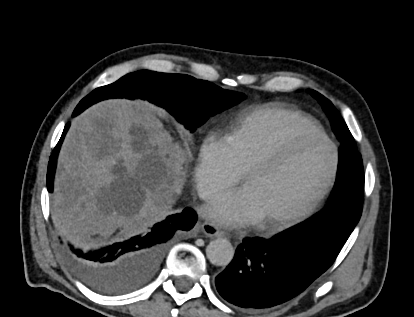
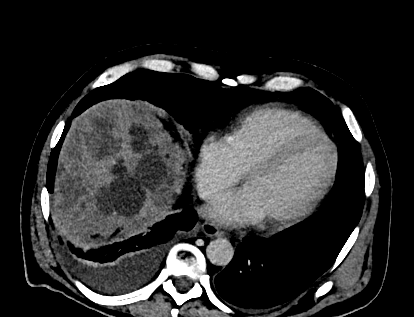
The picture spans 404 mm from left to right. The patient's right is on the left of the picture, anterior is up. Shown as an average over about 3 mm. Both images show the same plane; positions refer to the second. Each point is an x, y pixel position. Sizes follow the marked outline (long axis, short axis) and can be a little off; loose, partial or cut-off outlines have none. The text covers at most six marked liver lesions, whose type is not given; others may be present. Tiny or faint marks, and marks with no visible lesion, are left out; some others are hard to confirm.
CT of the upper abdomen with intravenous contrast, portal venous phase, axial slice, soft-tissue window, then liver window.
There are four marked areas on this slice; they are parts of two liver lesions. (1a) Large hypoattenuating part, in the liver, at (125, 196). It is larger on the slices below. (1b) Hypoattenuating part, in the liver, at (102, 143). It is larger on the slices below. (1c) Mildly hypoattenuating part in the right lobe, at (71, 188). It is larger on the slices below. (2) Hypoattenuating focal lesion, in the right lobe, at (82, 205). Part 1a measures about 15 HU against about 50 HU in the liver around it. It may consist of adjoining lesions.